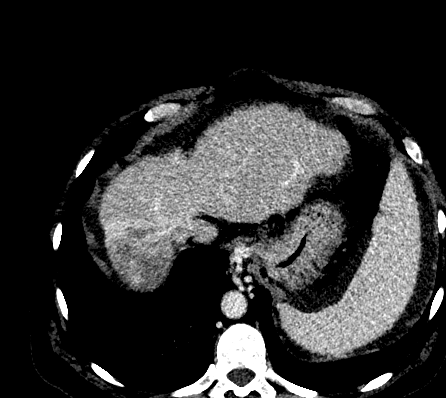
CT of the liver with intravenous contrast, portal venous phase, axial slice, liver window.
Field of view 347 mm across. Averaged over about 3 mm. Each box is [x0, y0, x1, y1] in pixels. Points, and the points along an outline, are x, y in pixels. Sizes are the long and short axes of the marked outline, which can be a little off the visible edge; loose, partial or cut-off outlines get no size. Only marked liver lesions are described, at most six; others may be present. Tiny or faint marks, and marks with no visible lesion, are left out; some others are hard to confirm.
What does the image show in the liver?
Hypoattenuating mass mainly in the right lobe, about 48 x 43 mm.
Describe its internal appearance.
Its attenuation is about 85 HU; the adjacent liver is about 115 HU.
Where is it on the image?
Outline: 131,229 152,229 166,238 168,261 160,281 153,286 145,287 142,286 136,280 130,280 126,278 118,267 113,254 114,245.